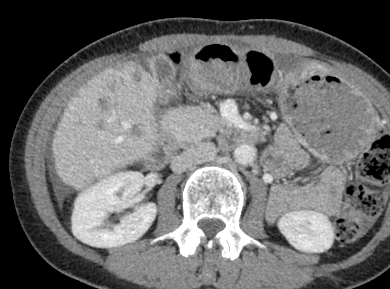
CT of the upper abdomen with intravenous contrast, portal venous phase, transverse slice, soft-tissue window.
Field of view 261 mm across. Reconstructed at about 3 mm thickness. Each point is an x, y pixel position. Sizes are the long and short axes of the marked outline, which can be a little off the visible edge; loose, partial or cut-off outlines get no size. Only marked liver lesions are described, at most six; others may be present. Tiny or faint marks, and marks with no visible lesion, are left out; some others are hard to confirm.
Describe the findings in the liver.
Five marked liver lesions are seen on this slice. (1) Hypoattenuating focal lesion, 9 by 7 mm, in the right liver lobe, anteriorly, at (103, 102). (2) Hypoattenuating lesion, 7 mm, in the right lobe, at (136, 130). (3) Hypoattenuating focal lesion, in the right lobe, anteriorly, at (113, 85). This slice passes near its lower end. (4) 5 mm hypoattenuating lesion in the liver, at (136, 76). (5) 4 mm hypoattenuating focal lesion in the right lobe, at (100, 125). Lesions 2, 4 and 5 are too small to characterize.